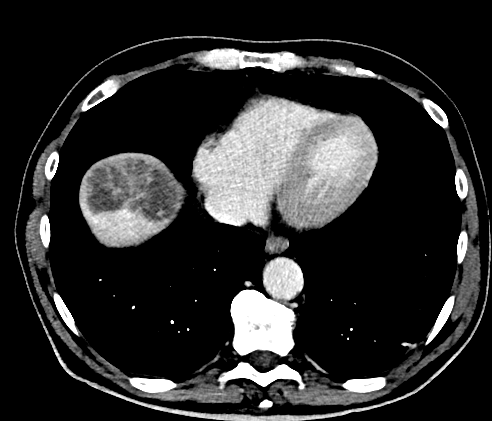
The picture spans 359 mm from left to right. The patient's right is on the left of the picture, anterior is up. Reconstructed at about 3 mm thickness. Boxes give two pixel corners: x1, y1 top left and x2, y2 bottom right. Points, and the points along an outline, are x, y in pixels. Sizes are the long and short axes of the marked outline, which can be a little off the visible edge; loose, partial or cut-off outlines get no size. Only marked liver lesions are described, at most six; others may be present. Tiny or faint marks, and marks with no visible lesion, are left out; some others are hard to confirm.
CT abdomen, portal venous phase, axial image, liver window.
Findings: This slice shows a large oval poorly enhancing, hypoattenuating lesion mainly in the right lobe. This slice passes near its upper end. It is hypoattenuating to the liver parenchyma by about 55 HU (55 versus 110 HU). It lies at (120, 183).
IMPRESSION: Large oval poorly enhancing, hypoattenuating lesion mainly in the right lobe on this slice.